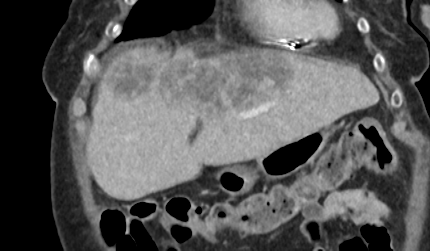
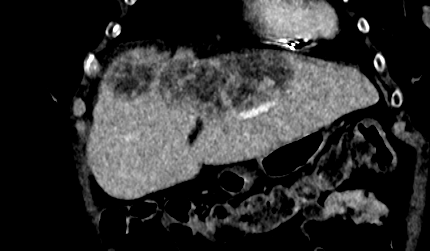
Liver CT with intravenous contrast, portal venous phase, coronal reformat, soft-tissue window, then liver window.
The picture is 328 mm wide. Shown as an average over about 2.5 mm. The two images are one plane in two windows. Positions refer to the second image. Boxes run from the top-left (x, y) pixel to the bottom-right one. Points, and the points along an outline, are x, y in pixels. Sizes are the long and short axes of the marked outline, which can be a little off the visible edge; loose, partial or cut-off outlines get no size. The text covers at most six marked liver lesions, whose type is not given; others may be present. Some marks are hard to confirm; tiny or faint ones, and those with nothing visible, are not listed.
On this image: A lobulated hypoattenuating mass is seen mostly in the left hepatic lobe; it measures about 145 by 48 mm overall on this plane. Its attenuation is about 65 HU; the adjacent liver is about 110 HU. It enhances only in part, measuring from about 35 to 100 HU. Its outline is notched, as when neighboring lesions touch. Outline: 248,50 278,51 293,74 285,90 274,90 253,107 231,109 218,118 173,107 154,86 146,94 124,99 115,95 104,80 109,68 124,55 133,56 138,63 162,66 165,60 179,56 205,60.
Conclusion: Lobulated hypoattenuating mass mostly in the left hepatic lobe, 14.5 cm on this plane.